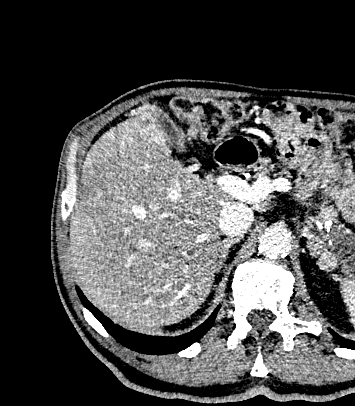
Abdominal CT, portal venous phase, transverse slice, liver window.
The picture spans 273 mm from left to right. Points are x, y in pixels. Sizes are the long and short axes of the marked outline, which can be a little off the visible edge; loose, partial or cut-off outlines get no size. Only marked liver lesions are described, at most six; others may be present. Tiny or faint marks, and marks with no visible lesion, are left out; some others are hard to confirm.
FINDINGS: This slice shows a hyperattenuating lesion in the right lobe. It is hyperattenuating to the liver parenchyma by about 30 HU (100 versus 70 HU). Location on the image: (144, 246).
IMPRESSION: Hyperattenuating lesion in the right lobe.